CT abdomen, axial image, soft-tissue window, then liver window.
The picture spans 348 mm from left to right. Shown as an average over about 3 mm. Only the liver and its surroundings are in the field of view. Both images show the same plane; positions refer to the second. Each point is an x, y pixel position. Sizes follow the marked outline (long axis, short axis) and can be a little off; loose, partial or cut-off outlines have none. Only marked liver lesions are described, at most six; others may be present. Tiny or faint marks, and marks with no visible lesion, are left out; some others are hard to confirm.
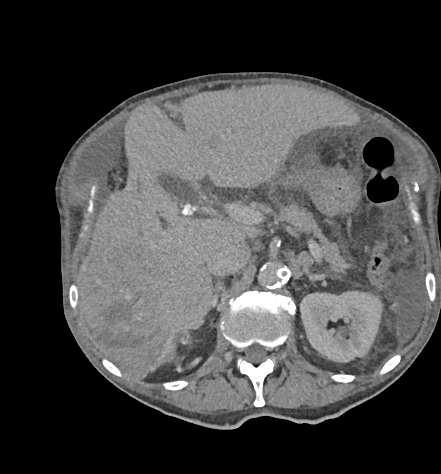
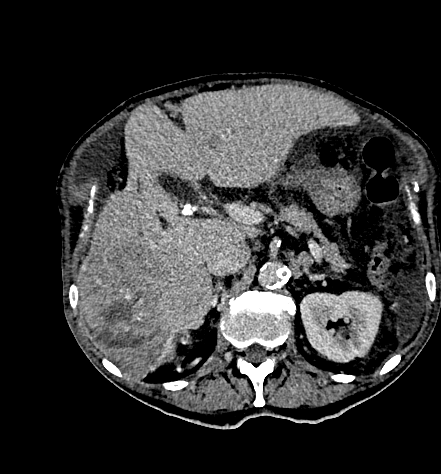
FINDINGS: This slice shows a large heterogeneous mass in the right liver lobe. It is larger on the slices above. Its outline is notched, as when neighboring lesions touch. Location on the image: (132, 261).
Conclusion: Large heterogeneous mass in the right liver lobe on this slice.